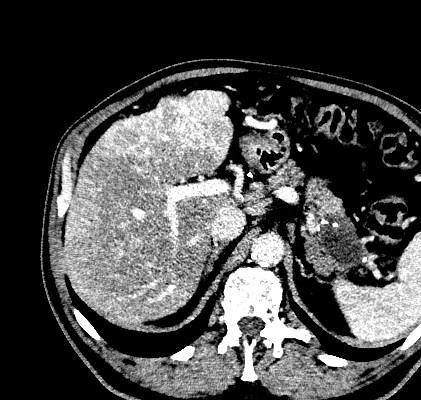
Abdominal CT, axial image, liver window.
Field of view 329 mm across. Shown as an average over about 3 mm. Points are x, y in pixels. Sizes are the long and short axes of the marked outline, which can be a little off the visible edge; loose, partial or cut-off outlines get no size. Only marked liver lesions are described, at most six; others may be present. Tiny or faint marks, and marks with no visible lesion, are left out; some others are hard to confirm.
Findings: One marked liver lesion appears as at least three separate parts on this slice. (1a) Part in the liver, subcapsular, at (170, 121). (1b) Part, mostly in the right hepatic lobe, at (123, 137). (1c) Part in the left liver lobe, at (215, 130).